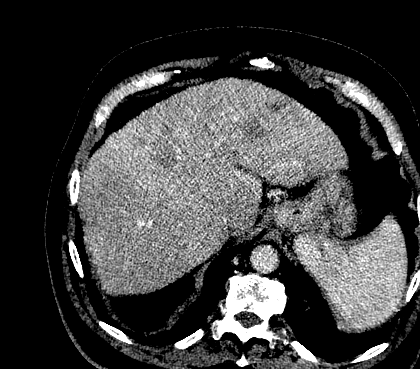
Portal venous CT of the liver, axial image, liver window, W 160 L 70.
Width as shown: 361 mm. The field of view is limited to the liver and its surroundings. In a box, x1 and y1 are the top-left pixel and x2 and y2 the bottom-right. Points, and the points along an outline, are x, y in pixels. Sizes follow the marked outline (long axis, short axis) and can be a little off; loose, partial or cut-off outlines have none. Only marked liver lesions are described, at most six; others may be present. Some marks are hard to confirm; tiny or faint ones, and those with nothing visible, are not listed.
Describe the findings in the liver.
At least two marked liver lesions are seen on this slice. (1) Lesion in the left lobe, at (260, 122). (2) Lesion, in the liver, at (164, 161).